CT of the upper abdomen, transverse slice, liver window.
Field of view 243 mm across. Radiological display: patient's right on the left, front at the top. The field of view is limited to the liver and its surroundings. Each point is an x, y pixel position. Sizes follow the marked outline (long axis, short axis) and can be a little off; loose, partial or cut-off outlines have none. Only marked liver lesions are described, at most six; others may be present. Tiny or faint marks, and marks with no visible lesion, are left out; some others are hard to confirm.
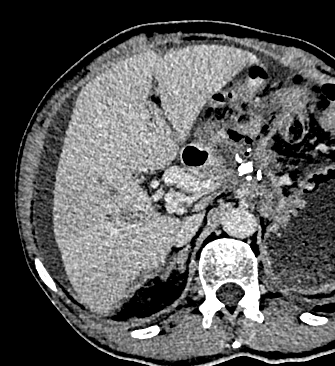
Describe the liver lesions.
Two marked liver lesions are seen on this slice. (1) Hypoattenuating lesion, in the right hepatic lobe, at (128, 216). (2) 0.6 cm hypoattenuating focal lesion in the right liver lobe, at (113, 191). At this size, lesion 2 is too small to characterize.
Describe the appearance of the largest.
Lesion 1 measures about 50 HU against about 75 HU in the liver around it.